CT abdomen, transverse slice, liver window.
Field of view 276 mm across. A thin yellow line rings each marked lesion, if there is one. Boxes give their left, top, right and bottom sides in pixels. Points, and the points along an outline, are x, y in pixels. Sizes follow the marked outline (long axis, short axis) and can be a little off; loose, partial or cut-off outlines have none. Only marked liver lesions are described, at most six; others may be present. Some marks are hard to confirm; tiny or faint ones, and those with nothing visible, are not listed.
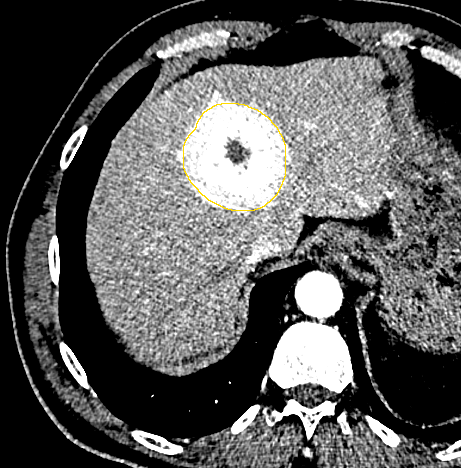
{"findings": "A round hyperattenuating mass lesion is seen in the liver; it measures about 6.6 x 6.1 cm on this slice.", "appearance": "Its attenuation is heterogeneous.", "impression": "Round hyperattenuating mass lesion, 6.6 cm, in the liver."}